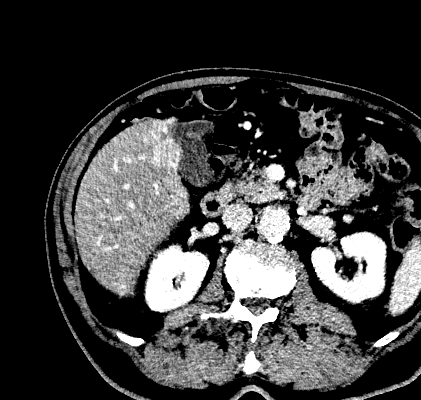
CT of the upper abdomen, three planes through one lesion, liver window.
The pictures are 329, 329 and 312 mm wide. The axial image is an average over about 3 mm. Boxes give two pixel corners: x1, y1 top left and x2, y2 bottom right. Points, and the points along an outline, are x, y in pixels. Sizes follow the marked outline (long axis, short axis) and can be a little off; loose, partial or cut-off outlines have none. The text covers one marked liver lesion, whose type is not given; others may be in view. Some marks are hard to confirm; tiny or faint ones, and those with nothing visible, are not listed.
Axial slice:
Hyperattenuating focal lesion in the liver. Its attenuation is about 95 HU; the adjacent liver is about 70 HU. It lies at (165, 153).
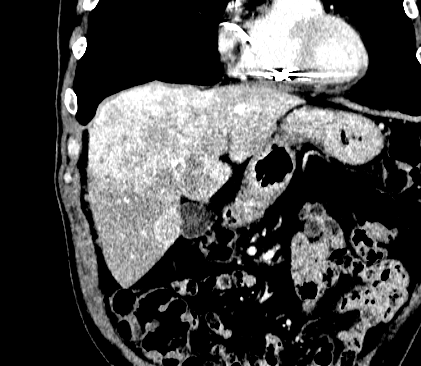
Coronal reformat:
26 by 21 mm. Its outline runs through 163,214 179,215 180,222 177,225 178,235 174,238 174,241 159,241 159,238 157,237 157,232 153,231 153,228 156,224 156,219 158,218 158,216 162,216.
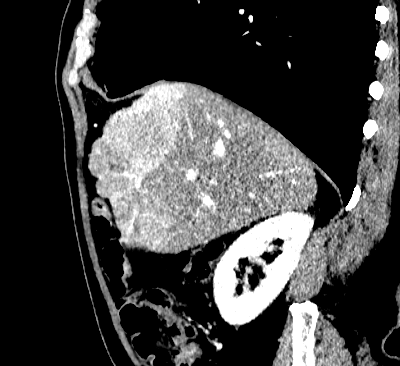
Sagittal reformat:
It lies at (154, 228).
Conclusion: Hyperattenuating focal lesion in the liver.